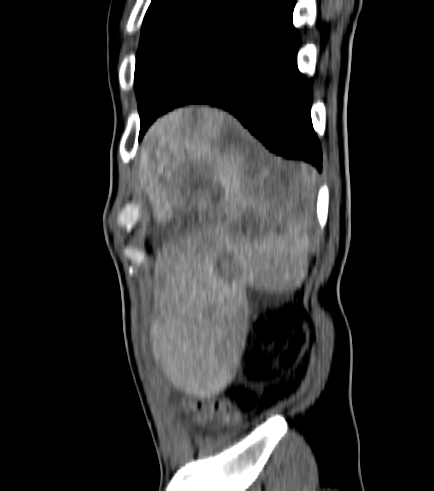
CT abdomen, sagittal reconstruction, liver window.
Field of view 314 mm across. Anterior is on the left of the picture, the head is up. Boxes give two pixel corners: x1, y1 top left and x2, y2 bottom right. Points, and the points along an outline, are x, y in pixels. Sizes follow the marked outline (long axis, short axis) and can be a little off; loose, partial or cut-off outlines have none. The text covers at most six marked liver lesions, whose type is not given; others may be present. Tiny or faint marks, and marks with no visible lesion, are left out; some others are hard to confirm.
{"findings": "This plane shows three marked areas, which belong to two liver lesions. (1a) Large hypoattenuating part, in the right hepatic lobe, at (275, 190). (1b) 2.7 x 1.9 cm oval hypoattenuating part in the right hepatic lobe, within x1=215 y1=249 x2=241 y2=283. (2) 1.2 x 1.0 cm faintly hypoattenuating focal lesion in the right hepatic lobe, within x1=203 y1=304 x2=216 y2=317.", "appearance": "Part 1a's attenuation is about 55 HU; the adjacent liver is about 75 HU. It may consist of adjoining lesions.", "impression": "Multiple liver lesions in the right lobe. All are hypoattenuating to the liver."}